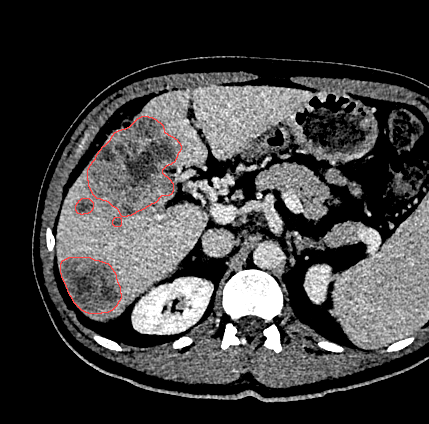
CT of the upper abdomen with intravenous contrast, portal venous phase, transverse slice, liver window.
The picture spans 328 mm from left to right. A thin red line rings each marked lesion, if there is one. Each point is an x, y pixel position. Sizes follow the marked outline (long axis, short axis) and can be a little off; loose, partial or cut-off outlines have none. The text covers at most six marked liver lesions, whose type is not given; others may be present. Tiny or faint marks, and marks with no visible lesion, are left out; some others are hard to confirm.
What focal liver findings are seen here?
There are four marked areas on this slice; they are parts of two liver lesions. (1a) Hypoattenuating part, 78 by 66 mm, mainly in the right lobe, at (127, 172). (2) Oval hypoattenuating, poorly enhancing lesion, 53 by 39 mm, in the right hepatic lobe, toward the back, abutting the liver capsule, at (92, 284). (1b) Hypoattenuating part, 14 by 11 mm, in the right lobe, at (85, 205). (1c) 7 mm hypoattenuating part in the right lobe, at (117, 221).
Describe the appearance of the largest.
Part 1a is hypoattenuating to the liver parenchyma by about 30 HU (60 versus 90 HU). It enhances only in part, measuring from about 25 to 85 HU.